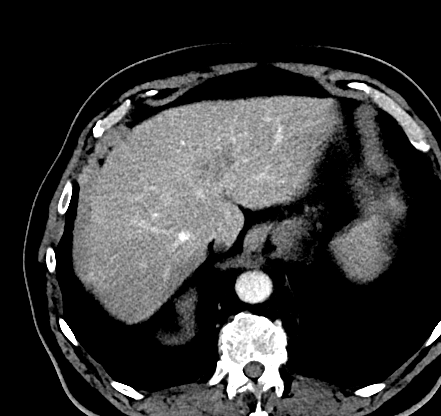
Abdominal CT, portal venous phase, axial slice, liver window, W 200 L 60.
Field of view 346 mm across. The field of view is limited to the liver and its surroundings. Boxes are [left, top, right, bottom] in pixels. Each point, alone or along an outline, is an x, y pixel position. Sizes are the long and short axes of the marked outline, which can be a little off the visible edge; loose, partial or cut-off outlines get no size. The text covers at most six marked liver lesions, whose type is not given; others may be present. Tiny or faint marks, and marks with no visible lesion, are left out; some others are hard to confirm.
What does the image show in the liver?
This slice shows an oval hypoattenuating lesion in the left liver lobe, about 34 x 20 mm.
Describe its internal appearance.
It is hypoattenuating to the liver parenchyma by about 20 HU (70 versus 90 HU).
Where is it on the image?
Position: [197, 148, 233, 181].